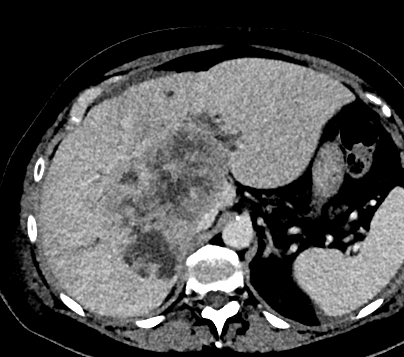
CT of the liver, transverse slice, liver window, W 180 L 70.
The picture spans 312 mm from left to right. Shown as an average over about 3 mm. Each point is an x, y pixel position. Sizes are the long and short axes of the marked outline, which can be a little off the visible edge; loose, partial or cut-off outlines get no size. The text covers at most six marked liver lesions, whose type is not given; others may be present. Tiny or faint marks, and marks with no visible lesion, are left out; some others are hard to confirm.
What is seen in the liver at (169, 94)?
Hypoattenuating lesion in the left liver lobe, about 0.6 cm. At this size it is too small to characterize.
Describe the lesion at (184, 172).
Lobulated hypoattenuating mass lesion in the liver, about 12.1 x 7.5 cm overall. Its attenuation is about 60 HU; the adjacent liver is about 90 HU. It is heterogeneous, ranging from about 25 to 85 HU. Its outline is notched, as when neighboring lesions touch.